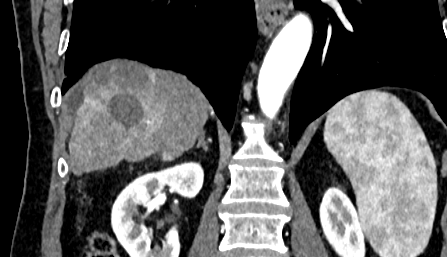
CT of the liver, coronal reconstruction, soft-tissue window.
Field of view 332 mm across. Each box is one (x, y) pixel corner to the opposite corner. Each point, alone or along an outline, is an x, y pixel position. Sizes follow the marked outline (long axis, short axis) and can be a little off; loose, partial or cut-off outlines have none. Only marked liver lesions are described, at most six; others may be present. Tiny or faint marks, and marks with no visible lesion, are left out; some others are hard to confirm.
On this image: There is a hypoattenuating lesion in the right liver lobe, subcapsular, measuring about 5.5 x 3.7 cm overall. Its attenuation is about 35 HU; the adjacent liver is about 80 HU. Its outline is notched, as when neighboring lesions touch. It lies within (90, 61) to (149, 127).
Impression: Hypoattenuating lesion in the right liver lobe, 5.5 cm on this plane.